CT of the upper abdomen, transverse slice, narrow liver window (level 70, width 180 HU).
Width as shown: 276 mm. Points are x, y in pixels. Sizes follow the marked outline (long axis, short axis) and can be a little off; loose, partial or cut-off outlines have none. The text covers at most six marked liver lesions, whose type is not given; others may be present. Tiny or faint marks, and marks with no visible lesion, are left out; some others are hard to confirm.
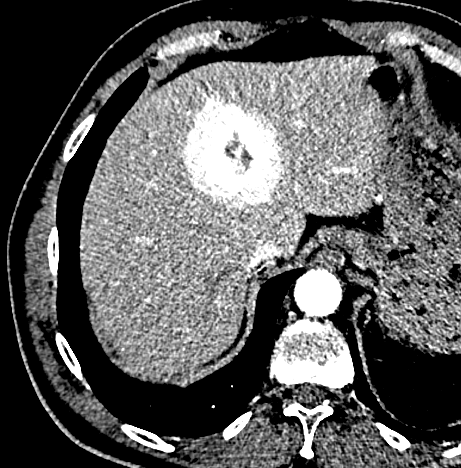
Findings: A rounded hyperattenuating lesion is seen in the liver; it measures about 64 x 54 mm on this slice. It is heterogeneous.
Summary: Rounded hyperattenuating lesion in the liver, up to 6.4 cm here.